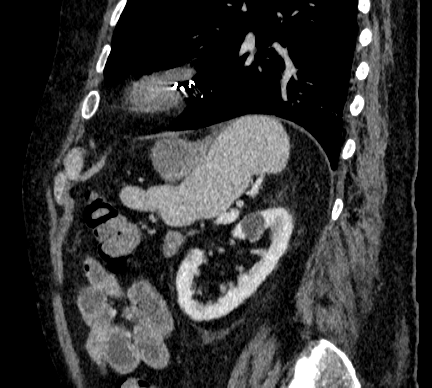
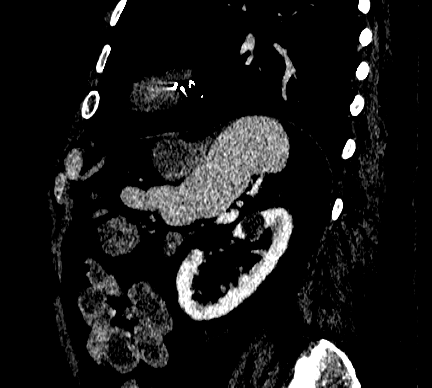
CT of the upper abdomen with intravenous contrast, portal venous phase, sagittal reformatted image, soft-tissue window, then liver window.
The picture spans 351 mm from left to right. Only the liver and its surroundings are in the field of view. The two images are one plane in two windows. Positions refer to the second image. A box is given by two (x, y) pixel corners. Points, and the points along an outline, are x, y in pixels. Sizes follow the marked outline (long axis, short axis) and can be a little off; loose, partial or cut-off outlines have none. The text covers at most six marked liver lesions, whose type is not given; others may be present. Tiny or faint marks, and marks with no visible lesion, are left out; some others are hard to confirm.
There is a lobulated mass in the left lobe, subcapsular, measuring about 3.9 x 3.4 cm overall. It is partially enhancing, ranging from about 25 to 70 HU. Its outline is notched, as when neighboring lesions touch. Position: (153, 135)-(200, 176).